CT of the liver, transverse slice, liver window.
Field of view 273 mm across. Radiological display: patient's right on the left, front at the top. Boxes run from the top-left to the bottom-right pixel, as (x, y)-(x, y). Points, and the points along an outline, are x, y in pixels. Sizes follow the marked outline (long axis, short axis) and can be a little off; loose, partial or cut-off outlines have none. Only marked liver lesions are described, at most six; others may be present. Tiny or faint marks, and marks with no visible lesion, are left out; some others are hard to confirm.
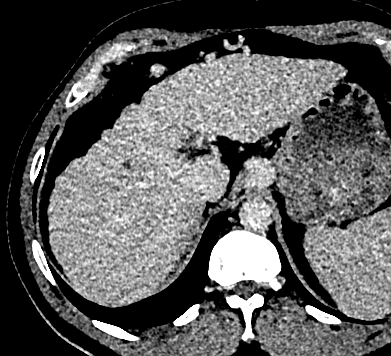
A hypoattenuating lesion is seen in the right liver lobe; it measures about 6 mm on this slice. At this size it is too small to characterize. Position: (124, 162)-(131, 168).